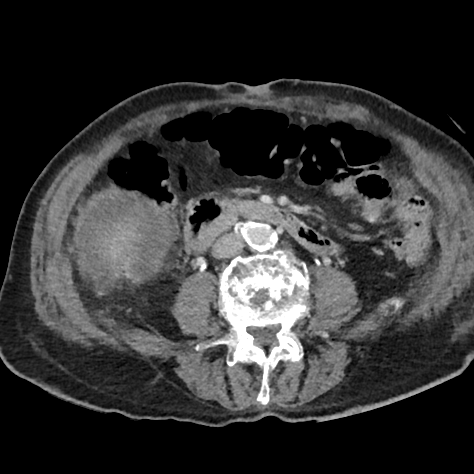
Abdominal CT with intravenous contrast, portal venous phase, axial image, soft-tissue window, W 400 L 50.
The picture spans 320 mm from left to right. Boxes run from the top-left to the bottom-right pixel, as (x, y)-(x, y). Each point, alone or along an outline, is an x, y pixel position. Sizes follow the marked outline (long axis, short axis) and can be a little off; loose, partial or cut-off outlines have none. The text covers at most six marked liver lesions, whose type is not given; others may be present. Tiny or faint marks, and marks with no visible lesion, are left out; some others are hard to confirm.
Description: This slice shows a large round mass in the right lobe. This slice passes near its lower end. It enhances only in part, measuring from about 25 to 85 HU. Location on the image: (120, 235).
Summary: Large round mass in the right lobe on this slice.